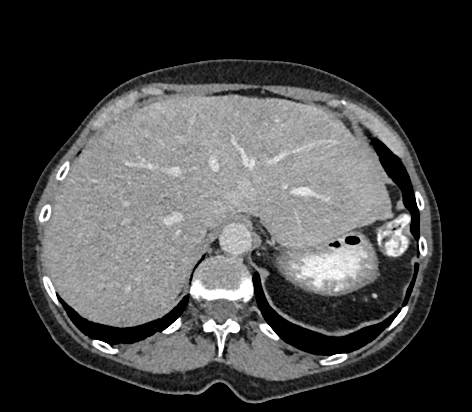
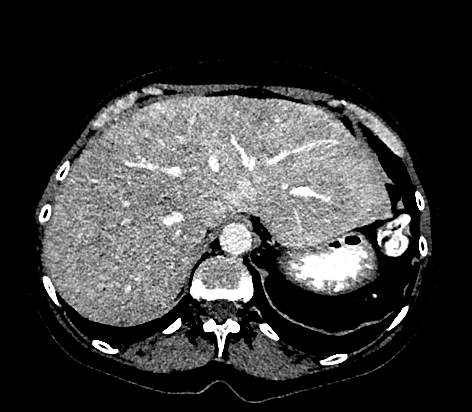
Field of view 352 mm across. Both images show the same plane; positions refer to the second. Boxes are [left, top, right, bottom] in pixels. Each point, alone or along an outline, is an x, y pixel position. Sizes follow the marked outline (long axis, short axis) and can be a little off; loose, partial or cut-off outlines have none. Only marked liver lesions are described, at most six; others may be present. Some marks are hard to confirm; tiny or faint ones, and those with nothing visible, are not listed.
Liver CT, portal venous phase, axial image, soft-tissue window, then liver window.
- Findings: Hypoattenuating focal lesion in the left hepatic lobe.
- Appearance: Its attenuation is about 80 HU; the adjacent liver is about 100 HU.
- Position: (259, 116).
- Impression: Hypoattenuating focal lesion in the left hepatic lobe.